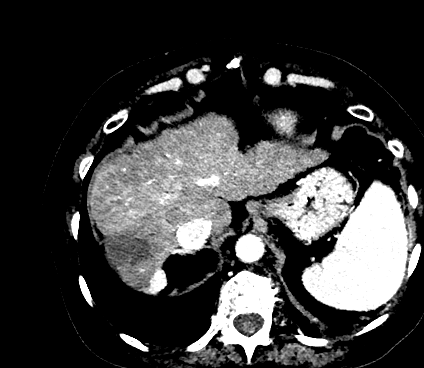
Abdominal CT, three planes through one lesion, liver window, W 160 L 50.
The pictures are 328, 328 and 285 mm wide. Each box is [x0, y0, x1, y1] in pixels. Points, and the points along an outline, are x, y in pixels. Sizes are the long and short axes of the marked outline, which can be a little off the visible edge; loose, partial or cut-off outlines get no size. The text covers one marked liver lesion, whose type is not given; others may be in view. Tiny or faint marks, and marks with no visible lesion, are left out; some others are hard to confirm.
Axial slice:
Hyperattenuating focal lesion in the liver, about 17 by 10 mm. Its attenuation is about 135 HU; the adjacent liver is about 55 HU. It lies within [150, 273, 164, 293].
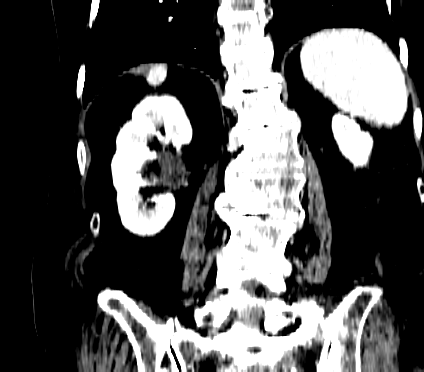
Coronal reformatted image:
17 by 12 mm. Its bounding box is [149, 66, 164, 84].
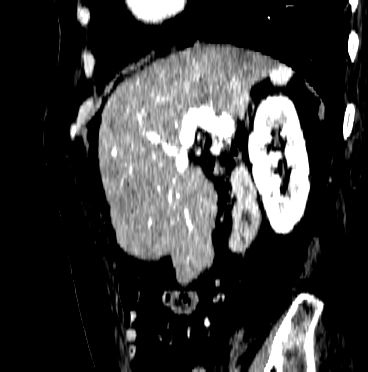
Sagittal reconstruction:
17 by 13 mm. Position: [273, 66, 293, 84].
Summary: Hyperattenuating focal lesion in the liver.